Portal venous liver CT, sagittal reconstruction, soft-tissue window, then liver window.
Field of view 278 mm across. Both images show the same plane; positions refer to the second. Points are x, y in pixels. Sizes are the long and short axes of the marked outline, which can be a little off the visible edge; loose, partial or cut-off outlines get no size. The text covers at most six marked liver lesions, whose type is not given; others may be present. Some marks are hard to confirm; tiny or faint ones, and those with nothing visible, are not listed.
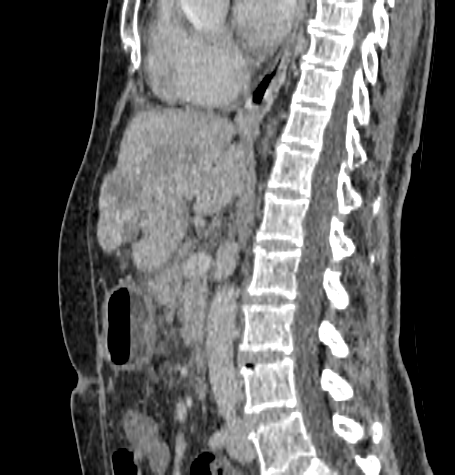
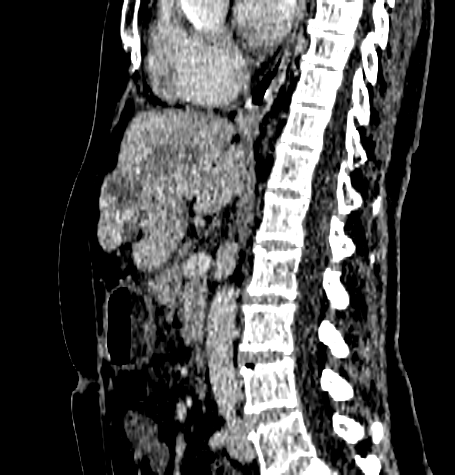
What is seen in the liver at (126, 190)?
Large hypoattenuating lesion mainly in the left lobe. It is hypoattenuating to the liver parenchyma by about 30 HU (65 versus 95 HU). It could be a cluster of lesions or two adjacent lesions that have merged.
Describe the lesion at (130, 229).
Hypoattenuating, poorly enhancing focal lesion in the left liver lobe. Its attenuation is about 60 HU; the adjacent liver is about 95 HU.